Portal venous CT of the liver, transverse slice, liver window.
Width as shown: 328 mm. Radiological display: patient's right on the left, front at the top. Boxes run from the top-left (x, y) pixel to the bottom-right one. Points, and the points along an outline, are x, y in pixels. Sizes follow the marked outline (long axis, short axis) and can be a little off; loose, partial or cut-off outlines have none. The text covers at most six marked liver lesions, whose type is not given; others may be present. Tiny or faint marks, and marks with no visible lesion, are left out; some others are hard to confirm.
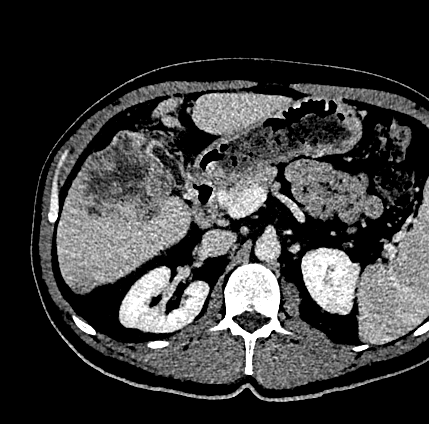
FINDINGS: This slice shows a hypoattenuating lesion mainly in the right lobe, abutting the liver capsule, about 75 x 66 mm. It measures about 50 HU against about 90 HU in the liver around it. It is partially enhancing, ranging from about 20 to 85 HU. Its bounding box is (78, 133) to (171, 220).
Summary: Hypoattenuating lesion mainly in the right lobe, up to 7.5 cm here.